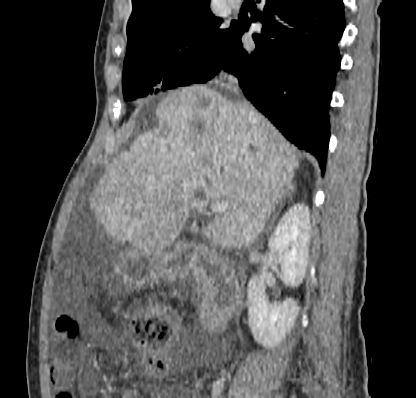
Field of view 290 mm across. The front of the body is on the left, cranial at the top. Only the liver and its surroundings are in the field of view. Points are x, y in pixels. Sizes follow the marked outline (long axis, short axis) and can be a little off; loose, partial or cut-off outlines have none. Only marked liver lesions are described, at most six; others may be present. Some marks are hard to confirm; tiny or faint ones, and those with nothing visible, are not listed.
CT of the liver, portal venous phase, sagittal reformat, soft-tissue window, W 400 L 50.
This plane shows three marked liver lesions. (1) Hypoattenuating mass, in the liver, at (205, 108). This plane passes near its edge. (2) 9 mm hypoattenuating lesion in the liver, at (199, 194). (3) Hypoattenuating lesion, in the liver, at (161, 131). At this size, lesion 2 is too small to characterize. Lesion 1 is hypoattenuating to the liver parenchyma by about 20 HU (85 versus 105 HU). It shows heterogeneous contrast enhancement, from about 40 to 115 HU.